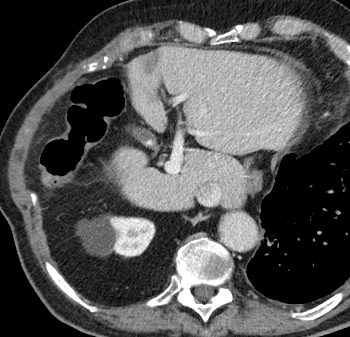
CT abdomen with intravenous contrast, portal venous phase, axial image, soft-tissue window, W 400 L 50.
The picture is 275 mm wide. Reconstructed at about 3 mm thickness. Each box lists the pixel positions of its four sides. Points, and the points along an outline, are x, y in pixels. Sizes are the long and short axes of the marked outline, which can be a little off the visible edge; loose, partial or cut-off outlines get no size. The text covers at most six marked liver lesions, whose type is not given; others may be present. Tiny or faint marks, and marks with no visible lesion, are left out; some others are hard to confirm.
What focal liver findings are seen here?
Hypoattenuating lesion in the liver, abutting the liver capsule, about 2.0 x 1.5 cm.
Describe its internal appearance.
It is hypoattenuating to the liver parenchyma by about 55 HU (70 versus 125 HU).
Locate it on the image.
It lies within left=140, top=51, right=159, bottom=73.